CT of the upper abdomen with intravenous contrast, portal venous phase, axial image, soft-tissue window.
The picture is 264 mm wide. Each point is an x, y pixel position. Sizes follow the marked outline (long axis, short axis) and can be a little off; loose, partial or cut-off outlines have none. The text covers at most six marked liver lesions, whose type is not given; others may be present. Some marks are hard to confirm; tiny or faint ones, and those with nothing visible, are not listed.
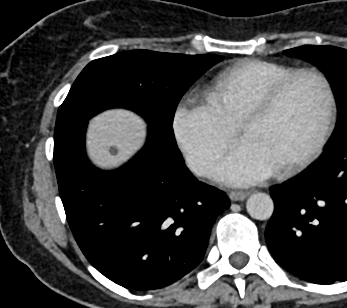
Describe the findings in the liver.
Hypoattenuating lesion in the right liver lobe, about 8 mm. It is too small to characterize.
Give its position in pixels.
Position: (113, 150).